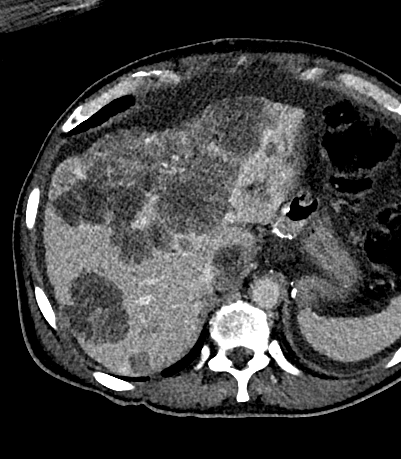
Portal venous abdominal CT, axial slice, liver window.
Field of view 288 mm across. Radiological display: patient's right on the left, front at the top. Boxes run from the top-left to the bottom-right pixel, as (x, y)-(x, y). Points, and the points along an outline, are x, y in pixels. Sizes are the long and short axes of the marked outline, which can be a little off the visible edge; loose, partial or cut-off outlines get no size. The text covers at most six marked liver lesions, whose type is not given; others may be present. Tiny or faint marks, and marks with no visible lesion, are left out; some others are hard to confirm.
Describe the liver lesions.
This slice shows at least eight marked areas, which belong to at least four liver lesions. (1a) Large hypoattenuating part, in the liver, at (110, 191). (2) 56 by 47 mm hypoattenuating, poorly enhancing lesion in the right hepatic lobe, toward the back, outline (82, 273) (97, 274) (111, 282) (122, 293) (123, 305) (128, 316) (128, 330) (122, 339) (115, 342) (108, 341) (94, 344) (81, 340) (68, 330) (61, 316) (61, 309) (69, 300) (70, 288) (73, 280). (1b) Poorly enhancing, hypoattenuating part, 47 by 43 mm, in the left hepatic lobe, outline (238, 98) (251, 98) (262, 101) (272, 110) (275, 117) (274, 123) (263, 129) (260, 146) (258, 149) (252, 154) (240, 158) (230, 155) (221, 147) (214, 137) (211, 120) (212, 111) (217, 104). (1c) Hypoattenuating, poorly enhancing part, 33 by 26 mm, in the liver, outline (235, 245) (239, 246) (246, 255) (246, 269) (238, 282) (228, 287) (222, 288) (216, 282) (216, 271) (212, 262) (213, 257) (216, 251) (220, 248). (1d) Hypoattenuating part, in the left hepatic lobe, at (260, 190). (3) Hypoattenuating lesion, 16 by 15 mm, in the right liver lobe, posteriorly, outline (139, 352) (144, 352) (149, 360) (147, 369) (141, 373) (134, 372) (131, 369) (129, 363) (130, 357) (133, 354).
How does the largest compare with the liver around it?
Part 1a is hypoattenuating to the liver parenchyma by about 45 HU (55 versus 100 HU). It enhances only in part, measuring from about 30 to 90 HU. It may consist of adjoining lesions.